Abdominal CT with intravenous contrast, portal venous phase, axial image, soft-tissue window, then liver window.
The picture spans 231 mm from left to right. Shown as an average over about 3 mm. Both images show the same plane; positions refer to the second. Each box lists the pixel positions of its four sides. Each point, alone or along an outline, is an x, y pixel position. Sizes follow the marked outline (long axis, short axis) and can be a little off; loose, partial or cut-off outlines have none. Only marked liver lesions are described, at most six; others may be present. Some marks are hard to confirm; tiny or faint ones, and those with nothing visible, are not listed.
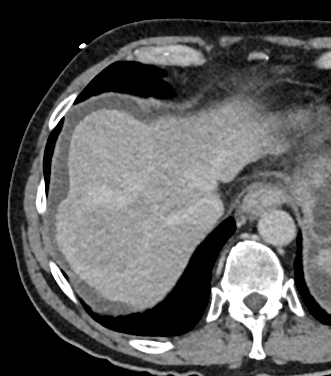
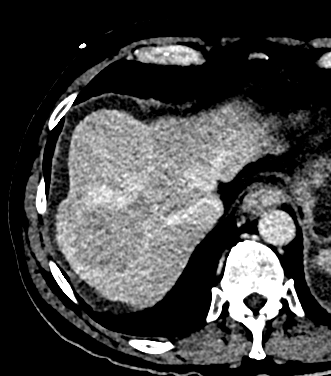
This slice shows a large slightly hypoattenuating mass lesion in the right hepatic lobe. Its attenuation is about 95 HU; the adjacent liver is about 110 HU. It could be a cluster of lesions or two adjacent lesions that have merged. It lies at (107, 238).